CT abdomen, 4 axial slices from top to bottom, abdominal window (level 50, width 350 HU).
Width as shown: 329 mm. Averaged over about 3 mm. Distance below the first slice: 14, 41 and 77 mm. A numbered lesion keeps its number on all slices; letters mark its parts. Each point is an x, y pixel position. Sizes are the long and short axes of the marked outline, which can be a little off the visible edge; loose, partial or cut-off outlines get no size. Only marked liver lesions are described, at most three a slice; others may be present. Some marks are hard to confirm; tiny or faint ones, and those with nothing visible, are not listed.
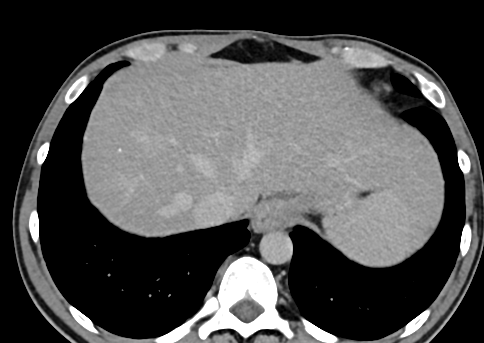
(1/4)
(1) There is a slightly hyperattenuating focal lesion in the right lobe. It measures about 100 HU against about 85 HU in the liver around it. Location on the image: (127, 182).
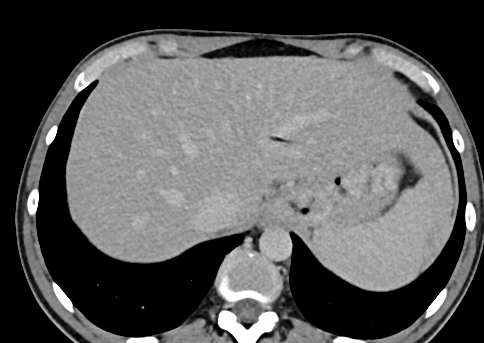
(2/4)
No marked lesion here.
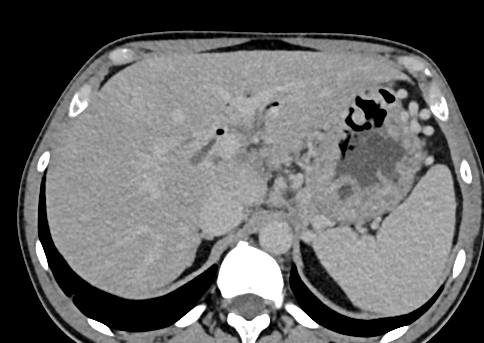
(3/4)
(2) There is a faintly hyperattenuating lesion in the liver. It is hyperattenuating to the liver parenchyma by about 15 HU (100 versus 85 HU). Position: (249, 191).
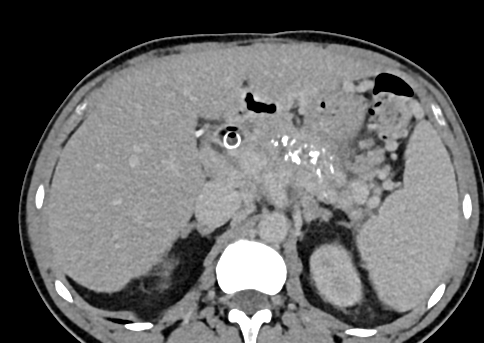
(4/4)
No liver lesion is outlined on this slice.
Impression: These slices show two marked liver lesions.